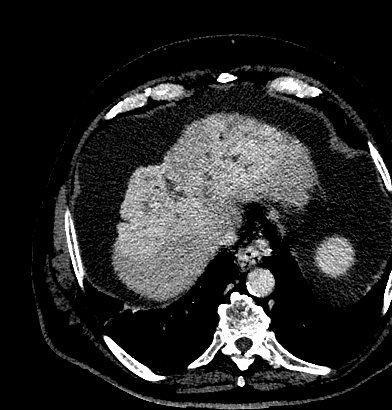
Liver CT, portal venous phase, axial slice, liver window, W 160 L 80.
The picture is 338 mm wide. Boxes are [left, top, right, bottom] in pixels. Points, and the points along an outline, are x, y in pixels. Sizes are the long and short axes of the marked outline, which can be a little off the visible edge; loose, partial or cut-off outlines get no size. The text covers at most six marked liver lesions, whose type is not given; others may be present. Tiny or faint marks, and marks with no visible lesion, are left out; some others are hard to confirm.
{"findings": "Three marked liver lesions are seen on this slice. (1) Lesion in the left liver lobe, at (232, 125). It is larger on the slices below. (2) 8 mm hypoattenuating lesion in the right hepatic lobe, outline 145,202 147,202 149,205 148,210 143,209 143,204. (3) Hypoattenuating lesion, 7 mm, in the left lobe, outline 206,173 211,178 209,180 205,179 204,177 204,174. At this size, lesions 2 and 3 are too small to characterize.", "impression": "Multiple liver lesions in both lobes."}